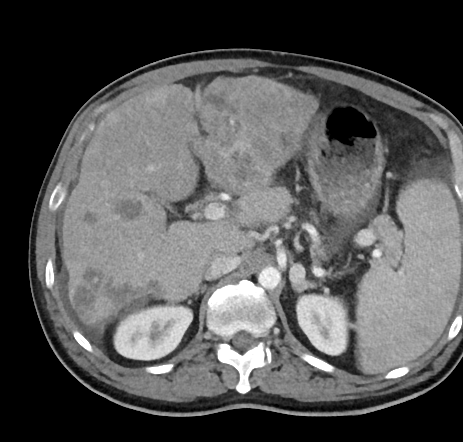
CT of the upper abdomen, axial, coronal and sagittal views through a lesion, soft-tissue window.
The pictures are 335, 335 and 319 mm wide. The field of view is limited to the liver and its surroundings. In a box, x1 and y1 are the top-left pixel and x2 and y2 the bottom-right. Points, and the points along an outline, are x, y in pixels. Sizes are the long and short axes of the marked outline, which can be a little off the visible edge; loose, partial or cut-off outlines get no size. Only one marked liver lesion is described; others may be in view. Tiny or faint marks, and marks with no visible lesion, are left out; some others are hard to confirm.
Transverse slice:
A hypoattenuating lesion is seen in the left hepatic lobe. It is hypoattenuating to the liver parenchyma by about 20 HU (55 versus 75 HU). Position: (242, 162).
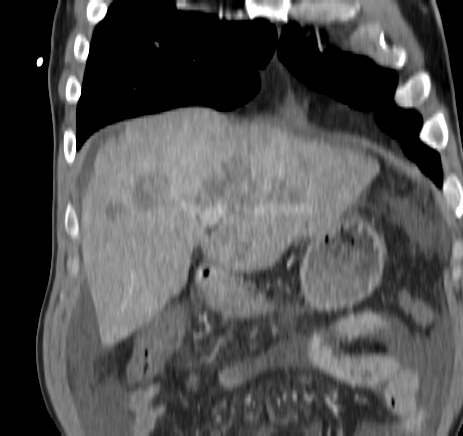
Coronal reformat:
Location on the image: (241, 250).
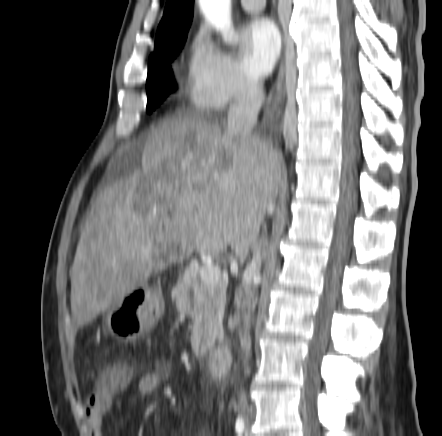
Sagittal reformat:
Position: (162, 252).
Impression: Hypoattenuating lesion in the left hepatic lobe.